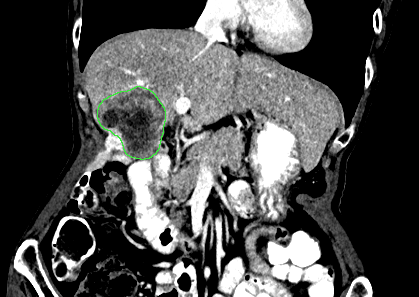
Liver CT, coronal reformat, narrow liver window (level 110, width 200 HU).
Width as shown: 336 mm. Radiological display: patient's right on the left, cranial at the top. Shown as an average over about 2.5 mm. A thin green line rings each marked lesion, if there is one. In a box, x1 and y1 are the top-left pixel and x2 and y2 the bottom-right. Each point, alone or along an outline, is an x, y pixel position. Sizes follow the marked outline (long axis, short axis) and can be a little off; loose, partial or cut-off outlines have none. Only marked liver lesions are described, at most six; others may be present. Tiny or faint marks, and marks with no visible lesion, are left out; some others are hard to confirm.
Description: There is a hypoattenuating mass mainly in the right lobe, measuring about 59 by 46 mm. Its attenuation is about 70 HU; the adjacent liver is about 125 HU. Its attenuation is heterogeneous, from about 30 to 115 HU.
Summary: Hypoattenuating mass mainly in the right lobe, up to 5.9 cm here.